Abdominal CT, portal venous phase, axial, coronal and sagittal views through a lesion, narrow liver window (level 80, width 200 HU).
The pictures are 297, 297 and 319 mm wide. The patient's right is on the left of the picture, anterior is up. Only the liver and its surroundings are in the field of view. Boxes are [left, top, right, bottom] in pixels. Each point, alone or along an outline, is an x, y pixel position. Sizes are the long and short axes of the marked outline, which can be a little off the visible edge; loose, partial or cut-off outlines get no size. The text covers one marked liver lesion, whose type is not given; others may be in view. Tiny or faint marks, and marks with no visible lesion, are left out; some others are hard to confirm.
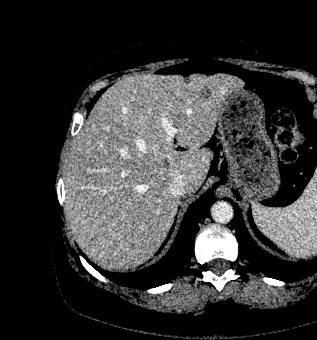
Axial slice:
Hypoattenuating, poorly enhancing lesion in the left liver lobe, about 12 x 10 mm. It is hypoattenuating to the liver parenchyma by about 35 HU (60 versus 95 HU). Its outline runs through 205,87 209,89 210,91 210,95 206,99 200,96 200,92.
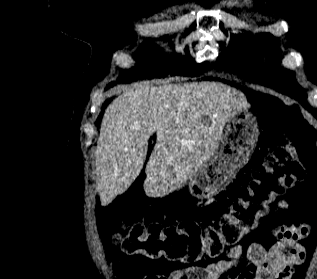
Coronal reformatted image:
13 x 9 mm. Its edge follows 203,114 205,114 209,117 211,121 209,126 205,125 201,122 200,117.
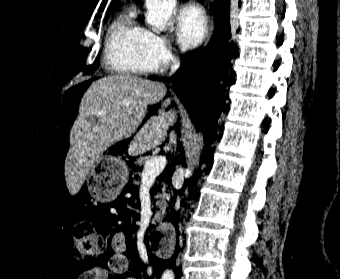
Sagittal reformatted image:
12 x 11 mm. Outline: 91,115 96,115 98,117 99,121 96,125 92,125 87,120 87,117.
IMPRESSION: The lesion spans 11 mm transverse, 12 mm anteroposterior and 12 mm craniocaudal, volume about 0.62 mL.